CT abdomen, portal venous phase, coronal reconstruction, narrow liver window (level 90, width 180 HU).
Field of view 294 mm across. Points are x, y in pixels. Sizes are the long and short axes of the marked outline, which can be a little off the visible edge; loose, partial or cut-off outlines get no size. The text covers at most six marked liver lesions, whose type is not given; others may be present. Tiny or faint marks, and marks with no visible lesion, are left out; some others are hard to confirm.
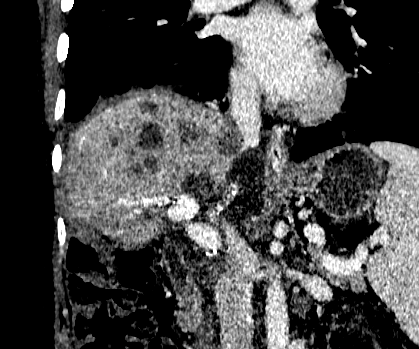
{"findings": "This plane shows six marked areas, which belong to two liver lesions. (1a) 39 by 21 mm hypoattenuating part in the right lobe, at (150, 141). (1b) Hypoattenuating part, 24 by 19 mm, mostly in the right hepatic lobe, at (196, 185). (1c) 21 by 19 mm round hypoattenuating, poorly enhancing part in the liver, at (229, 142). (2) 20 by 16 mm poorly enhancing, hypoattenuating focal lesion in the right hepatic lobe, at (188, 131). (1d) Poorly enhancing, hypoattenuating part, 12 by 8 mm, in the right liver lobe, at (149, 108). (1e) Hypoattenuating part, 8 mm, in the right lobe, at (113, 140).", "appearance": "Part 1a is hypoattenuating to the liver parenchyma by about 50 HU (45 versus 95 HU). It is partially enhancing, ranging from about 20 to 95 HU.", "impression": "Multiple liver lesions, up to 3.9 cm here. All are hypoattenuating to the liver."}